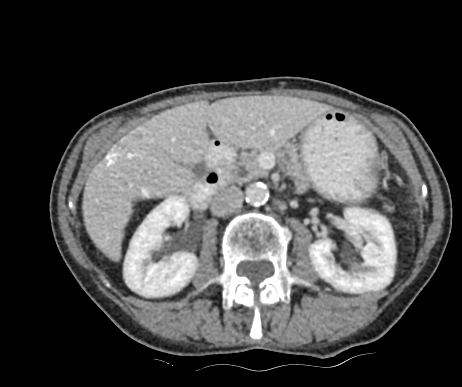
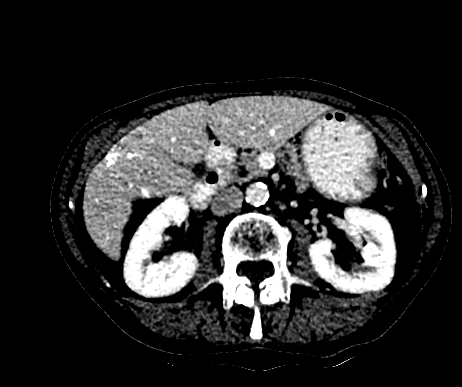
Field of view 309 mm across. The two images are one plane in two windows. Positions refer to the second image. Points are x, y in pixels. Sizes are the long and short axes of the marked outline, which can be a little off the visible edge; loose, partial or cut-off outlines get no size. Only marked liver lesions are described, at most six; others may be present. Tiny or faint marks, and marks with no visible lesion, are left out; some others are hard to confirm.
Liver CT with intravenous contrast, portal venous phase, axial slice, soft-tissue window, then liver window.
Findings: A hyperattenuating lesion is seen in the right lobe. This slice passes near its lower end. It lies at (109, 159).
Conclusion: Hyperattenuating lesion in the right lobe on this slice.